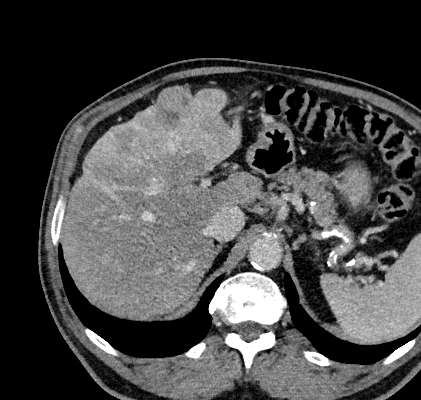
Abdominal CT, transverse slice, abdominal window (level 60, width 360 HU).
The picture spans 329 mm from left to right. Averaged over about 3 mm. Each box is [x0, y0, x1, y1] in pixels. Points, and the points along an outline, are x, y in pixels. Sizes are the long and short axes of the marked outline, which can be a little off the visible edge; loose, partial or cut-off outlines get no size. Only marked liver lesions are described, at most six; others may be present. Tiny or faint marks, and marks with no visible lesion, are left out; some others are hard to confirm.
FINDINGS: This slice shows four marked areas that join into one lesion outside it. (1a) Large part, in the liver, at (174, 104). (1b) Part mainly in the right lobe, at (125, 139). (1c) Lobulated part in the right hepatic lobe, at (102, 170). (1d) Part in the left liver lobe, at (215, 129). Part 1a's outline is notched, as when neighboring lesions touch.